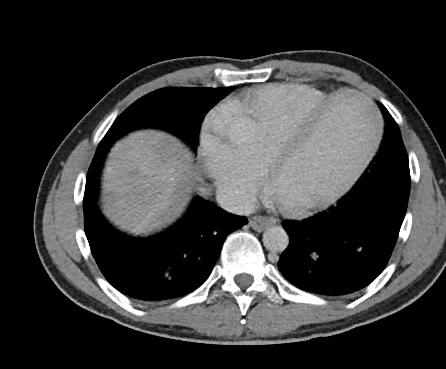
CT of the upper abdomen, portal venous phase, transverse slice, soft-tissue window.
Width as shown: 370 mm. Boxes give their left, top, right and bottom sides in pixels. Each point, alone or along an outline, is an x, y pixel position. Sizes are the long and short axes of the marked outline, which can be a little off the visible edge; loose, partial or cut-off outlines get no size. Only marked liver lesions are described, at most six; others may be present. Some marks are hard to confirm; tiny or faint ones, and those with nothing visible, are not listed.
{"findings": "This slice shows a large mass lesion mostly in the right hepatic lobe.", "position": "It lies at (143, 175).", "impression": "Large mass lesion mostly in the right hepatic lobe."}